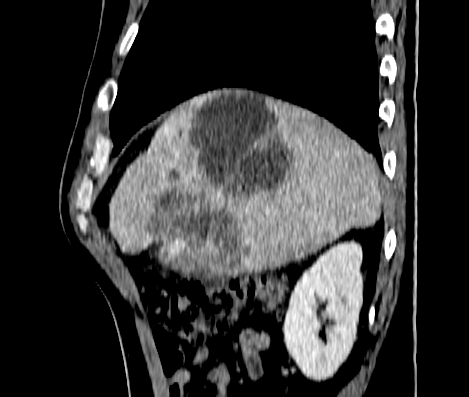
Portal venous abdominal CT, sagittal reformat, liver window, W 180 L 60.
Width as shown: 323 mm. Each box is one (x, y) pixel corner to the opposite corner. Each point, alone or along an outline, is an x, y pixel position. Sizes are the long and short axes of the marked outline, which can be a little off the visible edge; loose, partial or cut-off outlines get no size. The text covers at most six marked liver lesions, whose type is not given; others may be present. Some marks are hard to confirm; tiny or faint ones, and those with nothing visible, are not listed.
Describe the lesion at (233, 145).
Hypoattenuating lesion in the right liver lobe, about 79 by 67 mm. Its attenuation is about 25 HU; the adjacent liver is about 85 HU.
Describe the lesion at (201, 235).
Large hypoattenuating mass lesion in the right hepatic lobe. Its attenuation is about 55 HU; the adjacent liver is about 80 HU. It enhances only in part, measuring from about 25 to 80 HU.
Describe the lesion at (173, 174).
Hypoattenuating focal lesion in the right lobe, about 9 mm. It is too small to characterize.